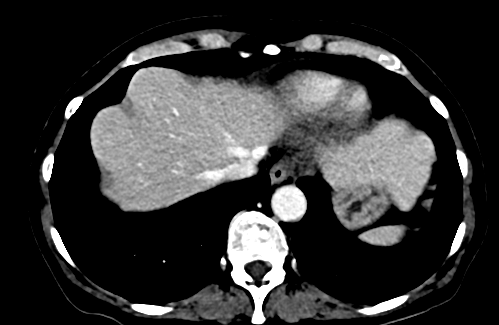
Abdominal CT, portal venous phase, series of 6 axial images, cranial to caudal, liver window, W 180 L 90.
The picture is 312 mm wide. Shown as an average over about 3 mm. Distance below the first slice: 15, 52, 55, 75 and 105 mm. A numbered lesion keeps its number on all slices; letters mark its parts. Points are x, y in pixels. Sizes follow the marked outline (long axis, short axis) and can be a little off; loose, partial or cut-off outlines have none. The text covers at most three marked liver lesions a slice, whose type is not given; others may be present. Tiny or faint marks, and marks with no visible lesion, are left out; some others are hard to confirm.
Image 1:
No focal liver lesion is marked on this slice. The liver measures about 115 HU.
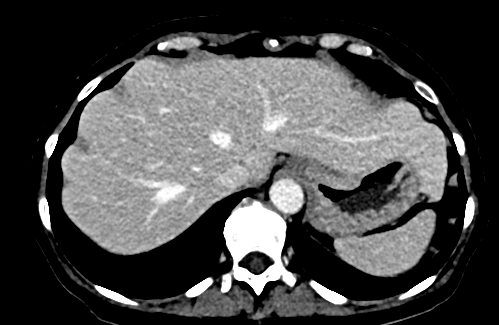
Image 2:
No marked lesion here. The liver measures about 115 HU.
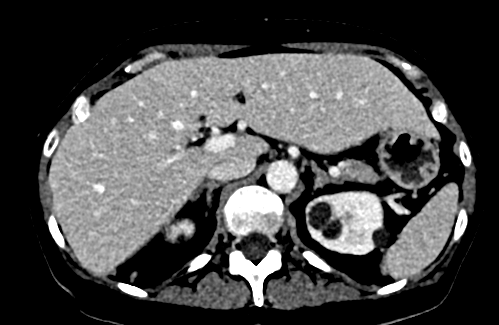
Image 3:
(1) This slice shows a hypoattenuating lesion in the liver, about 0.5 cm. At this size it is too small to characterize. Position: (202, 118).
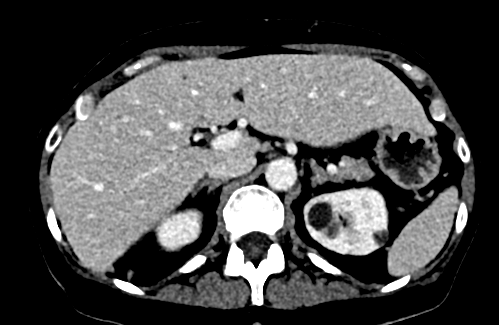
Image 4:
(2) There is a hypoattenuating lesion in the liver, measuring about 0.4 cm. At this size it is too small to characterize. Position: (184, 77).
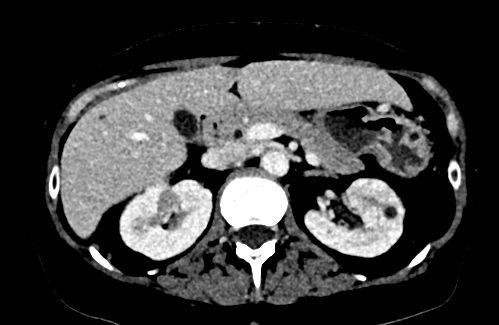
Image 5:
(3) A hypoattenuating lesion is seen in the right lobe; it measures about 0.6 x 0.4 cm on this slice. At this size it is too small to characterize. Location on the image: (101, 117).
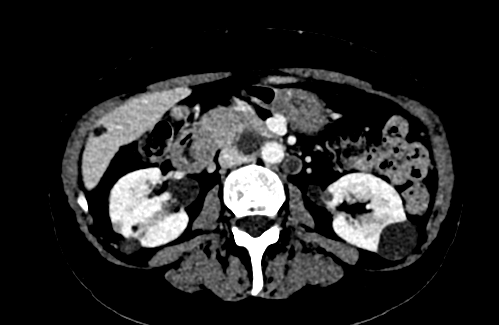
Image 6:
(4) There is an ovoid hypoattenuating focal lesion in the right lobe, measuring about 1.0 x 0.6 cm. It is hypoattenuating to the liver parenchyma by about 105 HU (10 versus 115 HU). Its margin is well defined. Location on the image: (99, 130).
IMPRESSION: Four liver lesions are marked in the scan. The largest spans 9 mm transverse, 8 mm anteroposterior and 8 mm craniocaudal, volume about 0.26 mL.